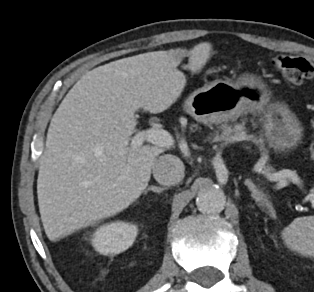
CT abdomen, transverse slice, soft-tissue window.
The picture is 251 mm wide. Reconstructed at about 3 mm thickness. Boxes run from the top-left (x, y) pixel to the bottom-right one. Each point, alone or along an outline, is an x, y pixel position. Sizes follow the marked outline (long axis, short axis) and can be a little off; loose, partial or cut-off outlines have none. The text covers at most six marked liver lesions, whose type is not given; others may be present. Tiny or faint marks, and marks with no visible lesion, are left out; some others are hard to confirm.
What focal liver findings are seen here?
A hypoattenuating lesion is seen in the left hepatic lobe.
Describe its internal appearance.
Its attenuation is about 50 HU; the adjacent liver is about 85 HU.
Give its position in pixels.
Position: (177, 53).